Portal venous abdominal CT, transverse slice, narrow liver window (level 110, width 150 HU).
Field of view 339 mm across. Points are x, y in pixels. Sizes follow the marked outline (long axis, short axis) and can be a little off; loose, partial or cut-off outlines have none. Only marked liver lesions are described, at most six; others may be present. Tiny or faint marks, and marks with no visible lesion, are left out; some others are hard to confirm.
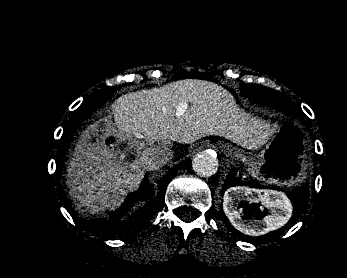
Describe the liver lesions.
This slice shows two marked areas that join into one lesion outside it. (1a) Hypoattenuating part mainly in the right lobe, at (123, 150). (1b) Hypoattenuating part in the right lobe, at (102, 125).
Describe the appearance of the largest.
Part 1a measures about 70 HU against about 95 HU in the liver around it. It is partially enhancing, ranging from about 30 to 100 HU.